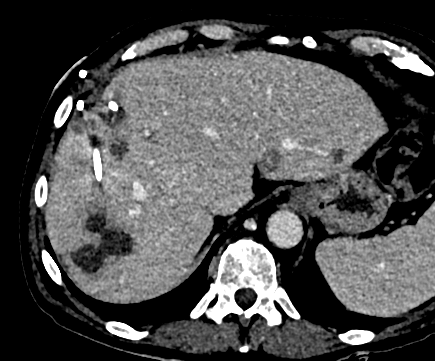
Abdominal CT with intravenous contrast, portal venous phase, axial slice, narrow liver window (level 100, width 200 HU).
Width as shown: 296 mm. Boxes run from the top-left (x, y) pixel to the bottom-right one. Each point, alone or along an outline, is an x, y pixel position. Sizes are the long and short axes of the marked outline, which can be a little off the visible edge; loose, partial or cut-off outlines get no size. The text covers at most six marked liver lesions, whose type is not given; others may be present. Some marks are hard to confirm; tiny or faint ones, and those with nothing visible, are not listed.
This slice shows six marked liver lesions. (1) Lobulated hypoattenuating lesion, in the right hepatic lobe, toward the back, at (109, 241). It is larger on the slices above. (2) Hypoattenuating focal lesion, 1.8 x 1.4 cm, in the liver, outline 269,149 277,150 281,154 282,159 279,167 275,171 265,173 261,170 259,162 263,154. (3) Hypoattenuating, poorly enhancing lesion, in the right liver lobe, toward the front, at (112, 118). (4) Round poorly enhancing, hypoattenuating lesion in the right hepatic lobe, at (118, 148). This slice passes near its upper end. (5) Poorly enhancing, hypoattenuating lesion, 1.0 x 1.0 cm, in the left liver lobe, outline 335,149 341,149 344,152 344,157 340,162 334,162 330,156 331,152. (6) 0.8 cm hypoattenuating focal lesion in the right lobe, outline 75,121 79,121 82,126 81,130 78,132 72,128 72,124. At this size, lesion 6 is too small to characterize. Lesion 1's attenuation is about 30 HU; the adjacent liver is about 105 HU. It enhances only in part, measuring from about 15 to 75 HU. It could be a cluster of lesions or two adjacent lesions that have merged. It is well circumscribed.